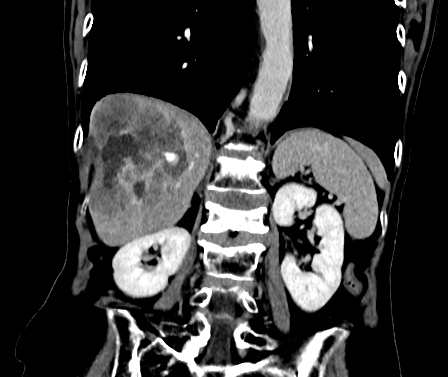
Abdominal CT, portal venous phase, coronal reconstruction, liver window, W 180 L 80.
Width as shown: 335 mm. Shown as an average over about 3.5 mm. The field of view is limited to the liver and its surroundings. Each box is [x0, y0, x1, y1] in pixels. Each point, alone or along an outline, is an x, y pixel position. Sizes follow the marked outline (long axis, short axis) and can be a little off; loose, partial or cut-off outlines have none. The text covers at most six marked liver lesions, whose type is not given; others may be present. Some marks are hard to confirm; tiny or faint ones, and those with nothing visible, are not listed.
There is a large lobulated hypoattenuating mass in the right lobe, abutting the liver capsule. It is hypoattenuating to the liver parenchyma by about 25 HU (60 versus 85 HU). It enhances only in part, measuring from about 25 to 90 HU. It may consist of adjoining lesions. It lies at (137, 141).